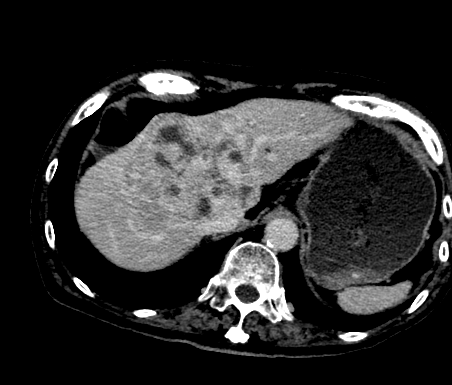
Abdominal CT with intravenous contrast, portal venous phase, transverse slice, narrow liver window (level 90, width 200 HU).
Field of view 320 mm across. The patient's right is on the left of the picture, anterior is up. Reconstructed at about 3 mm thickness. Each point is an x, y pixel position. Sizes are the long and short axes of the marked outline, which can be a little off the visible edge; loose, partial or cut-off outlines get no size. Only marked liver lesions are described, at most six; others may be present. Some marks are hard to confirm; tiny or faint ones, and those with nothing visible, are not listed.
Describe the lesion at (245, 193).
Hypoattenuating lesion in the liver. It measures about 60 HU against about 110 HU in the liver around it.
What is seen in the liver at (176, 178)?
Large lesion with heterogeneous contrast enhancement in the liver. Its values run from about 45 to 125 HU. It could be a cluster of lesions or two adjacent lesions that have merged.